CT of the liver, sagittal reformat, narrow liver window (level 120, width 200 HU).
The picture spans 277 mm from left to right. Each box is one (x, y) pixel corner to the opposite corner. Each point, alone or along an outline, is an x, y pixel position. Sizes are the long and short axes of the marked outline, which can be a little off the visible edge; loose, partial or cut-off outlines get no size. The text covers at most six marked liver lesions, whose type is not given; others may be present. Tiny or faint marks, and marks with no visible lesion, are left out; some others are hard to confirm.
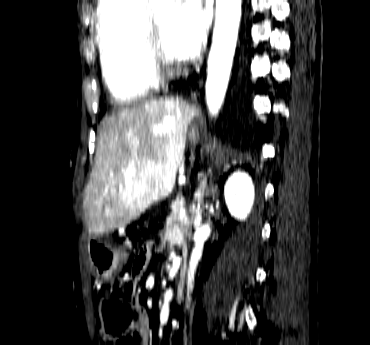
Description: Two focal liver lesions are marked on this plane. (1) Lobulated hyperattenuating lesion mostly in the left hepatic lobe, at (140, 186). (2) Hyperattenuating lesion in the left liver lobe, at (132, 140). Lesion 1's attenuation is about 210 HU; the adjacent liver is about 170 HU. It could be a cluster of lesions or two adjacent lesions that have merged.
Conclusion: Two liver lesions in the left lobe on this plane.